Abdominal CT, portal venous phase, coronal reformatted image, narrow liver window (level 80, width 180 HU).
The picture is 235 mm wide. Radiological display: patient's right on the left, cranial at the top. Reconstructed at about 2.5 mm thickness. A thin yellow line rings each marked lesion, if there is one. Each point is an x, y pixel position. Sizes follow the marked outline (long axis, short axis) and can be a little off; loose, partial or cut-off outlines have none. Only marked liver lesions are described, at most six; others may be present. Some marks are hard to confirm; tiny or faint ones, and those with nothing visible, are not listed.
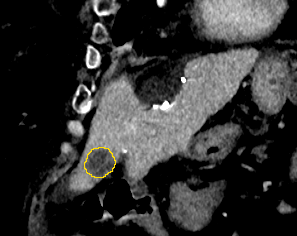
On this image: There is a round poorly enhancing, hypoattenuating focal lesion in the right hepatic lobe, measuring about 24 x 22 mm. Its attenuation is about 40 HU; the adjacent liver is about 95 HU.
IMPRESSION: Round poorly enhancing, hypoattenuating focal lesion in the right hepatic lobe, 2.4 cm on this plane.